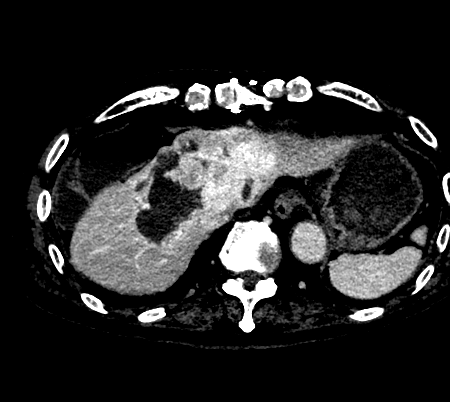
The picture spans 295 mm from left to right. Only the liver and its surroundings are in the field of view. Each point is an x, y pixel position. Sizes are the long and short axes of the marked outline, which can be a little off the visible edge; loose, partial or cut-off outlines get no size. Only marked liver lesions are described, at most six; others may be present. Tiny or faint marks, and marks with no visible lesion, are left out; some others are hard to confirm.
Portal venous liver CT, axial image, liver window.
On this image: One marked liver lesion appears as two separate parts on this slice. (1a) Large part with heterogeneous enhancement in the liver, at (225, 169). (1b) Hypoattenuating part, in the right lobe, at (141, 186). Part 1a is partially enhancing, ranging from about 25 to 205 HU.